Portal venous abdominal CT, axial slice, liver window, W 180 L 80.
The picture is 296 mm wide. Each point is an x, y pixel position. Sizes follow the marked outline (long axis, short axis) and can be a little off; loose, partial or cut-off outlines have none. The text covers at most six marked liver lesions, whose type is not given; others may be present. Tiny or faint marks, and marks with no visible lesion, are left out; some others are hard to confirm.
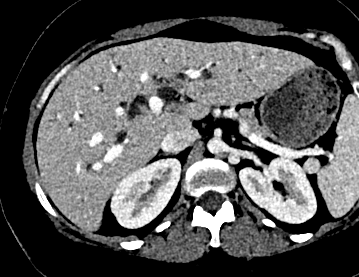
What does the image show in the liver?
A hypoattenuating, poorly enhancing focal lesion is seen in the liver. This slice passes near its upper end.
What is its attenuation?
It measures about 60 HU against about 95 HU in the liver around it.
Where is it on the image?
Location on the image: (165, 84).